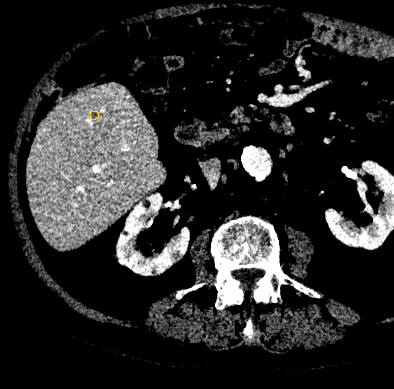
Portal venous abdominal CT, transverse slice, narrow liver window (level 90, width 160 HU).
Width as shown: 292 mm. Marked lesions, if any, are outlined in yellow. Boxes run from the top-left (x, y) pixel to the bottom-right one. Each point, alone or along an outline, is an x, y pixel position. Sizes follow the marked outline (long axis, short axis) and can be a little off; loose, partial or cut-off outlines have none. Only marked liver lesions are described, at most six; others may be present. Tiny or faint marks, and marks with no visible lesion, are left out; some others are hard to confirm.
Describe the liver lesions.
This slice shows a hypoattenuating focal lesion in the right liver lobe, toward the front, about 6 mm.